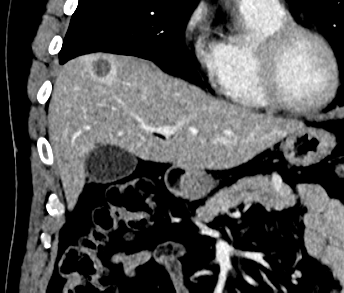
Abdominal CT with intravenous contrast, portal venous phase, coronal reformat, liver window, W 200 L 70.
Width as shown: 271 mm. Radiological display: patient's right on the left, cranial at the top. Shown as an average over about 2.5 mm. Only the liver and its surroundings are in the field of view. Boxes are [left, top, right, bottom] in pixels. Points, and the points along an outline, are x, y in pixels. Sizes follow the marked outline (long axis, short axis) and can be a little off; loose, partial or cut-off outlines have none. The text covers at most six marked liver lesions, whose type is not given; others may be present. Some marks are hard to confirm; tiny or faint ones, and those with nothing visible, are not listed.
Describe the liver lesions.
Hypoattenuating, poorly enhancing focal lesion in the right lobe, about 15 by 14 mm.
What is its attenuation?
It measures about 45 HU against about 95 HU in the liver around it.
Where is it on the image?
Its bounding box is [93, 58, 110, 76].